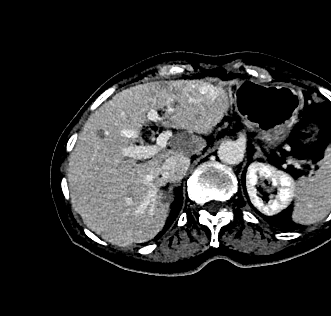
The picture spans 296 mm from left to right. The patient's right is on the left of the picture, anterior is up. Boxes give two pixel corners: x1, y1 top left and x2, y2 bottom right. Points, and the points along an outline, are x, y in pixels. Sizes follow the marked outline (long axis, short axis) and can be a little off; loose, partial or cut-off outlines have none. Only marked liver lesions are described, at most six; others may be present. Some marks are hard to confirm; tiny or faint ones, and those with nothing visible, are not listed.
CT of the upper abdomen, portal venous phase, axial slice, narrow liver window (level 90, width 160 HU).
On this image: This slice shows three marked liver lesions. (1) Oval hypoattenuating focal lesion, 29 x 20 mm, in the liver, within x1=171 y1=132 x2=202 y2=153. (2) Hypoattenuating focal lesion in the left lobe, at (210, 80). (3) 9 mm hypoattenuating focal lesion in the right hepatic lobe, within x1=96 y1=129 x2=104 y2=138. Lesion 3 is too small to characterize. Lesion 1's attenuation is about 75 HU; the adjacent liver is about 105 HU.
Impression: Three liver lesions in both lobes, the largest 2.9 cm on this slice. All are hypoattenuating to the liver.